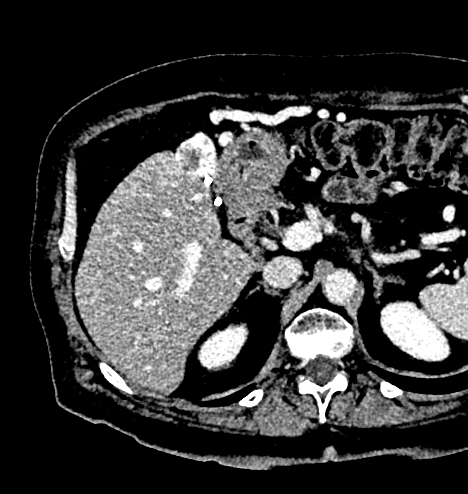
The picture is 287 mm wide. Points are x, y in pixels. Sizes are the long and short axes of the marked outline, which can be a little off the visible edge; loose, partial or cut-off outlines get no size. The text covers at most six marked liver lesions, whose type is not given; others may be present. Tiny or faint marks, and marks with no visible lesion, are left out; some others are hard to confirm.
Portal venous liver CT, axial image, liver window.
Findings: A heterogeneous lesion is seen in the liver; it measures about 25 x 21 mm on this slice.
Summary: Heterogeneous lesion in the liver, 2.5 cm on this slice.